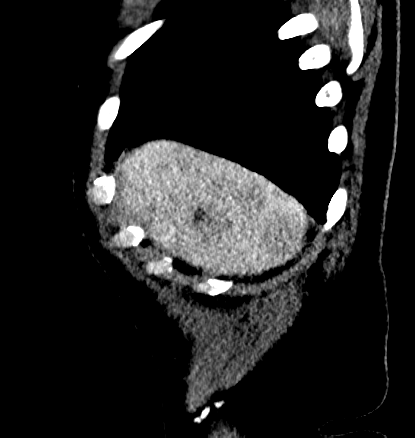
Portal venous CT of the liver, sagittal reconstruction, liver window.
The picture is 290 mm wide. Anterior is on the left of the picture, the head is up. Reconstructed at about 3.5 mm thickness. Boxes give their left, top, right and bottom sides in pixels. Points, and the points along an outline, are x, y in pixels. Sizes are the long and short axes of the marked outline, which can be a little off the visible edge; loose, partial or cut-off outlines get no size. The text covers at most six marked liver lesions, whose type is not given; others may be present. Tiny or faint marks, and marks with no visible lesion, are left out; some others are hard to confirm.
FINDINGS: At least three marked liver lesions are seen on this plane. (1) Hypoattenuating lesion in the right hepatic lobe, at (209, 221). (2) Hypoattenuating lesion in the right hepatic lobe, at (280, 239). (3) Faintly hypoattenuating lesion, in the right liver lobe, at (241, 198). Lesion 1 is hypoattenuating to the liver parenchyma by about 20 HU (80 versus 100 HU). It enhances only in part, measuring from about 35 to 100 HU.
Conclusion: Multiple liver lesions in the right lobe. All are hypoattenuating to the liver.